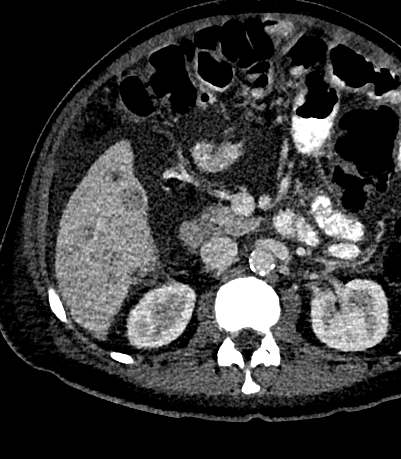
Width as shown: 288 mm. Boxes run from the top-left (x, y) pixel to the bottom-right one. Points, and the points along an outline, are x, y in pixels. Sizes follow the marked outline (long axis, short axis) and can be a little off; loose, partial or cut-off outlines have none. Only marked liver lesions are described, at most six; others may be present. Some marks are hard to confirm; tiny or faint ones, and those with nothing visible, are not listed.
Portal venous liver CT, axial slice, liver window, W 200 L 90.
{"findings": "This slice shows at least two marked liver lesions. (1) 1.7 x 1.6 cm round hypoattenuating lesion in the right lobe, within (121, 188) to (143, 209). (2) 0.7 cm hypoattenuating focal lesion in the right liver lobe, within (111, 172) to (120, 181). Lesion 2 is too small to characterize.", "appearance": "Lesion 1's attenuation is about 80 HU; the adjacent liver is about 105 HU.", "impression": "Multiple liver lesions in the right lobe, up to 1.7 cm here."}